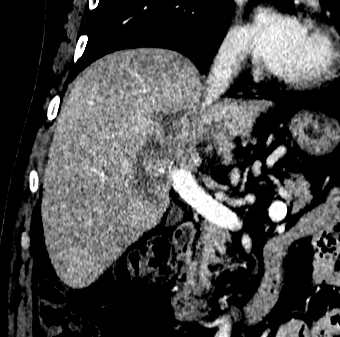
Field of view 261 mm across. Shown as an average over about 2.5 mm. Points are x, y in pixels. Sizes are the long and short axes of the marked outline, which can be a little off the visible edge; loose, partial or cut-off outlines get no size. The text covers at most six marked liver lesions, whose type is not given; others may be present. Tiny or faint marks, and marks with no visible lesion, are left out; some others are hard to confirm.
CT of the upper abdomen with intravenous contrast, portal venous phase, coronal reformat, liver window, W 180 L 80.
On this image: Large hypoattenuating lesion in the liver. It measures about 70 HU against about 95 HU in the liver around it. It is partially enhancing, ranging from about 30 to 105 HU. It may consist of adjoining lesions. It lies at (179, 139).
Impression: Large hypoattenuating lesion in the liver.